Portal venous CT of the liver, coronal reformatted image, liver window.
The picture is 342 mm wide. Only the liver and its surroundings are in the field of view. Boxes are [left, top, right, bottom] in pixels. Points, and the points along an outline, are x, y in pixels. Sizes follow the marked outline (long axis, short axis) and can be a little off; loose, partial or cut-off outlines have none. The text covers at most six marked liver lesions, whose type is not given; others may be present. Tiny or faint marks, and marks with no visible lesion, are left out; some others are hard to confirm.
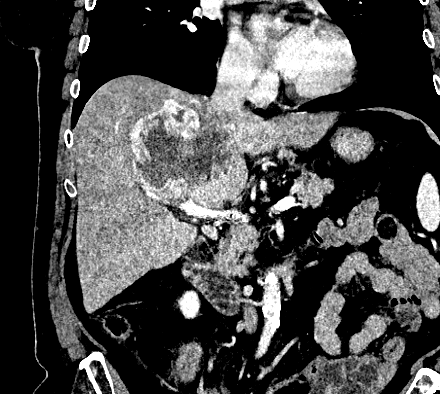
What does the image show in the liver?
A large mass lesion with heterogeneous enhancement is seen in the liver.
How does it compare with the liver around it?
It enhances only in part, measuring from about 20 to 125 HU.
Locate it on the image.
Position: (189, 146).